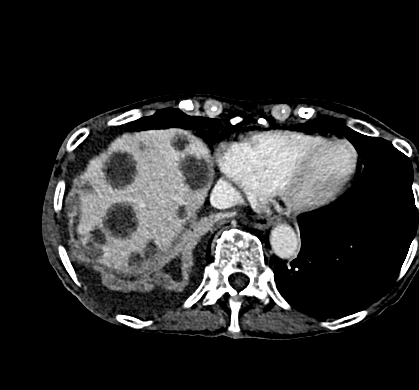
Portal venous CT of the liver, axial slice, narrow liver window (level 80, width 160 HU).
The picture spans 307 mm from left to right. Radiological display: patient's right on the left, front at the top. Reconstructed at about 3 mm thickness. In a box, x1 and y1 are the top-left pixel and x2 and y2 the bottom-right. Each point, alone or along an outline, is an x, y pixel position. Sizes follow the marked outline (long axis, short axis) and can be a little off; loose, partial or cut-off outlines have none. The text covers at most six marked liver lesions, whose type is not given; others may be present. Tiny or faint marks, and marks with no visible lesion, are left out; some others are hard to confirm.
Description: This slice shows at least seven marked areas, which belong to at least four liver lesions. (1a) Poorly enhancing, hypoattenuating part in the right liver lobe, 54 x 26 mm overall, outline 116,203 128,204 133,208 137,219 136,229 132,234 125,238 109,237 101,248 101,255 95,260 92,260 91,257 80,257 76,251 78,244 84,241 85,236 90,230 102,223 108,208. (1b) Round hypoattenuating part, 28 x 26 mm, in the right hepatic lobe, within x1=102 y1=151 x2=136 y2=188. (2) Hypoattenuating, poorly enhancing lesion, in the liver, at (197, 172). It is larger on the slices below. (1c) Hypoattenuating, poorly enhancing part, in the right lobe, toward the back, at (152, 253). (3) Rounded hypoattenuating, poorly enhancing focal lesion, 14 x 13 mm, in the liver, within x1=171 y1=133 x2=189 y2=151. (4) 9 mm hypoattenuating lesion in the liver, within x1=177 y1=206 x2=186 y2=217. Lesion 4 is too small to characterize. Part 1a's attenuation is about 40 HU; the adjacent liver is about 105 HU. Its outline is notched, as when neighboring lesions touch.
Impression: Multiple liver lesions. All are hypoattenuating to the liver.